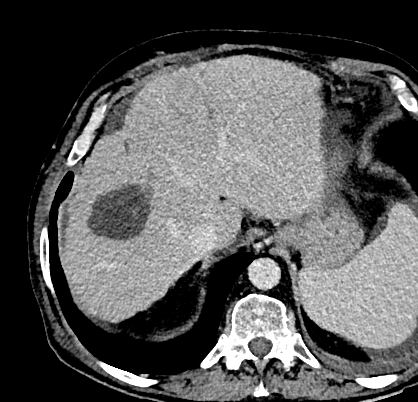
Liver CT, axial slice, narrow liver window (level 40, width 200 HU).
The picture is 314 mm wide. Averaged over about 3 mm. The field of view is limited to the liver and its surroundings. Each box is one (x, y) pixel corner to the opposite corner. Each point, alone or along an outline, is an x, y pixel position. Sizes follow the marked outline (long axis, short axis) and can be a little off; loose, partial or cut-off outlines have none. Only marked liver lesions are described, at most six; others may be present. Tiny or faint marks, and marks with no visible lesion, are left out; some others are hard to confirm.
FINDINGS: An oval hypoattenuating focal lesion is seen in the right hepatic lobe; it measures about 5.3 x 3.9 cm on this slice. It is hypoattenuating to the liver parenchyma by about 60 HU (5 versus 65 HU). It is well defined. Location on the image: (88, 185) to (150, 239).
IMPRESSION: Oval hypoattenuating focal lesion in the right hepatic lobe, 5.3 cm on this slice.